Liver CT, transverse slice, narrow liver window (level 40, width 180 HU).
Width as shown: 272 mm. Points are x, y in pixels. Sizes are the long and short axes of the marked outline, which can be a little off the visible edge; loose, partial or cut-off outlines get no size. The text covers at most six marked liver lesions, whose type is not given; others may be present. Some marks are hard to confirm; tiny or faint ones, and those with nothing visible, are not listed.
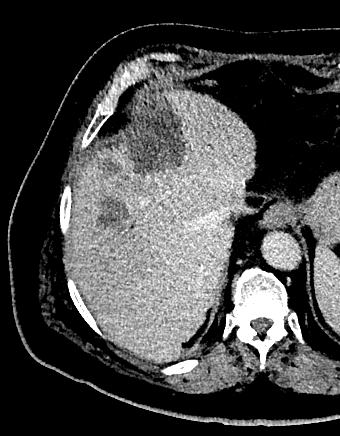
This slice shows three marked areas that join into one lesion outside it. (1a) Ovoid hypoattenuating part, 68 x 51 mm, in the liver, at (153, 144). (1b) Round hypoattenuating part, 29 x 26 mm, in the right hepatic lobe, at (113, 213). (1c) 19 x 14 mm hypoattenuating part in the right lobe, at (109, 168). Part 1a's attenuation is about 20 HU; the adjacent liver is about 65 HU.